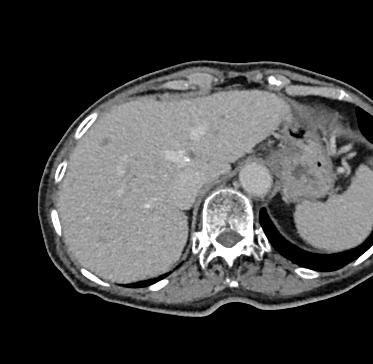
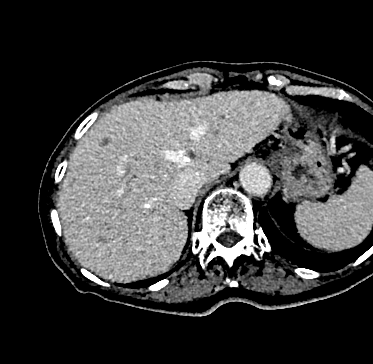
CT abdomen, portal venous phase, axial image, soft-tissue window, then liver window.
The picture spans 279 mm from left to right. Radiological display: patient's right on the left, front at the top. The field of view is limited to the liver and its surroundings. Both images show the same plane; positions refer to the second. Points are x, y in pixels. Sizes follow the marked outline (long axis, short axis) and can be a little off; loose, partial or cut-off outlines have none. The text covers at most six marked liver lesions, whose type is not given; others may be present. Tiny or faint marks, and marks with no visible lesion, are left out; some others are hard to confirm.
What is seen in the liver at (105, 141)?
Hypoattenuating lesion in the right hepatic lobe, about 0.7 x 0.5 cm. It is too small to characterize.
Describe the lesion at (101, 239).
Hypoattenuating focal lesion in the right hepatic lobe, posteriorly, about 0.5 cm. At this size it is too small to characterize.